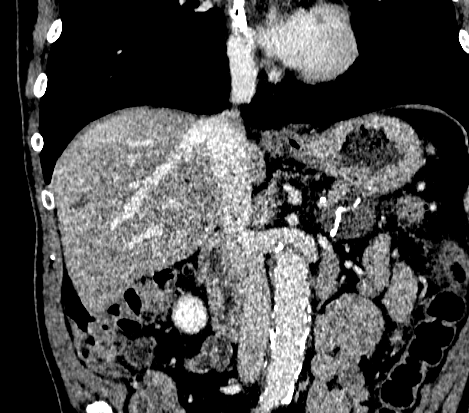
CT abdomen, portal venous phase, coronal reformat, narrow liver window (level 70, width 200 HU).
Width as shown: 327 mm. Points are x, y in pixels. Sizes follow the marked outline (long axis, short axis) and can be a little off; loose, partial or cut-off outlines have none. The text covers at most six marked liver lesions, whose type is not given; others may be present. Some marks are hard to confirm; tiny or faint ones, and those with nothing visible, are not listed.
- Findings: Hypoattenuating focal lesion in the right lobe, about 14 by 8 mm.
- Appearance: It measures about 40 HU against about 90 HU in the liver around it.
- Position: It lies at (84, 199).
- Impression: Hypoattenuating focal lesion in the right lobe, 1.4 cm on this plane.